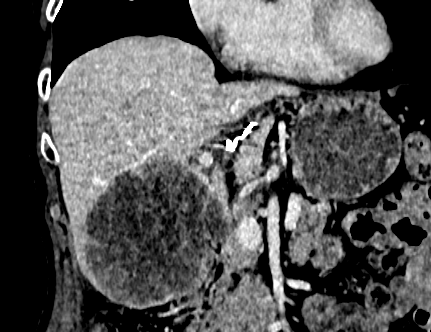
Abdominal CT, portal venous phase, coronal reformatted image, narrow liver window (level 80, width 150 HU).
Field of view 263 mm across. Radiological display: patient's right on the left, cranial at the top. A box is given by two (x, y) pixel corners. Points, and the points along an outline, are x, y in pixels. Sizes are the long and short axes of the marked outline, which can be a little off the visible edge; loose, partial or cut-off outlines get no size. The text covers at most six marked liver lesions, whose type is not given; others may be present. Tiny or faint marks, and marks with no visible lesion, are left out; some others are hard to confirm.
FINDINGS: A large hypoattenuating, poorly enhancing mass lesion is seen mostly in the right hepatic lobe. It is hypoattenuating to the liver parenchyma by about 55 HU (40 versus 95 HU). Position: (145, 234).
IMPRESSION: Large hypoattenuating, poorly enhancing mass lesion mostly in the right hepatic lobe on this plane.